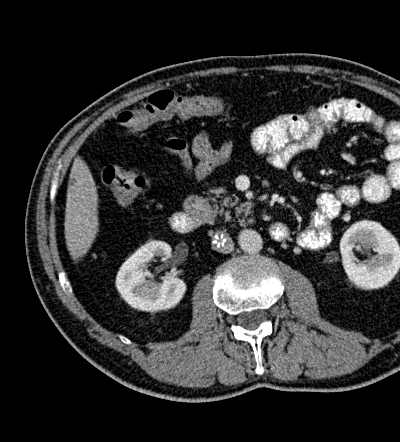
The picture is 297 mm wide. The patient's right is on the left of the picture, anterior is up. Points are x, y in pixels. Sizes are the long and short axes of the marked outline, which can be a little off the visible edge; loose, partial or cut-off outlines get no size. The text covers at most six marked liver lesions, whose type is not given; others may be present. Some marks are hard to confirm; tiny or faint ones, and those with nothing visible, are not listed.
CT abdomen with intravenous contrast, portal venous phase, axial image, soft-tissue window.
On this image: A hypoattenuating focal lesion is seen in the right hepatic lobe; it measures about 5 mm on this slice. At this size it is too small to characterize. Position: (72, 180).
IMPRESSION: Hypoattenuating focal lesion, 5 mm, in the right hepatic lobe.